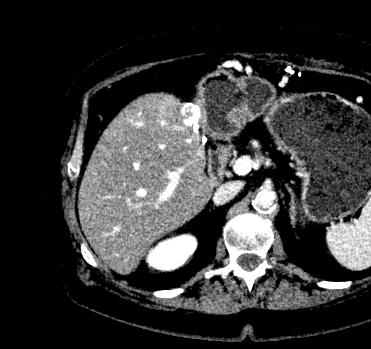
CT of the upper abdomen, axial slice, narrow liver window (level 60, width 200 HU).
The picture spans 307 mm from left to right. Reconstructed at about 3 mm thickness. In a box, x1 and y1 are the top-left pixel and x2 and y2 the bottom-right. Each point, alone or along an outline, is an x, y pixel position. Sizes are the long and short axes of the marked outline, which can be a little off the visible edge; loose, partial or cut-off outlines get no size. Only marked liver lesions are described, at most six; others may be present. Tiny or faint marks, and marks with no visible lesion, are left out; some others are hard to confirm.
FINDINGS: A round hyperattenuating focal lesion is seen in the liver; it measures about 18 x 17 mm on this slice. A markedly hyperattenuating focus of over 300 HU lies within it at (195, 108). Outline: 189,103 195,103 199,107 200,116 198,119 193,122 188,122 183,120 182,107.
IMPRESSION: Round hyperattenuating focal lesion in the liver, 1.8 cm on this slice.